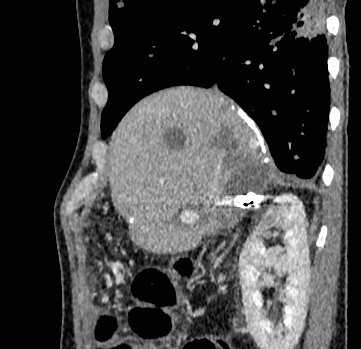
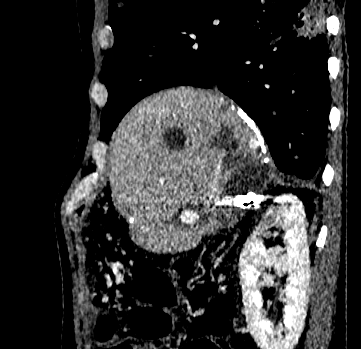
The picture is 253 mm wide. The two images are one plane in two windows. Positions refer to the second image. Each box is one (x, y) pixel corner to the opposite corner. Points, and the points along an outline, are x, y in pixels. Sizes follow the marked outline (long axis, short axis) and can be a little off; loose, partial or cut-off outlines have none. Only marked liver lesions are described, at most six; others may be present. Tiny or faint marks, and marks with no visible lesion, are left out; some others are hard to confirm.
Abdominal CT, portal venous phase, sagittal reformatted image, soft-tissue window, then liver window.
This plane shows three marked areas, which belong to two liver lesions. (1a) Lobulated hypoattenuating part, 5.3 x 3.6 cm overall, in the right lobe, toward the back, within (210, 126) to (269, 196). (2) 1.8 x 1.6 cm round hypoattenuating focal lesion in the right hepatic lobe, within (164, 127) to (185, 150). (1b) 0.7 x 0.5 cm hypoattenuating part in the right liver lobe, toward the back, within (221, 103) to (228, 112). Part 1a is hypoattenuating to the liver parenchyma by about 55 HU (40 versus 95 HU). It enhances only in part, measuring from about 15 to 80 HU. It may consist of adjoining lesions.